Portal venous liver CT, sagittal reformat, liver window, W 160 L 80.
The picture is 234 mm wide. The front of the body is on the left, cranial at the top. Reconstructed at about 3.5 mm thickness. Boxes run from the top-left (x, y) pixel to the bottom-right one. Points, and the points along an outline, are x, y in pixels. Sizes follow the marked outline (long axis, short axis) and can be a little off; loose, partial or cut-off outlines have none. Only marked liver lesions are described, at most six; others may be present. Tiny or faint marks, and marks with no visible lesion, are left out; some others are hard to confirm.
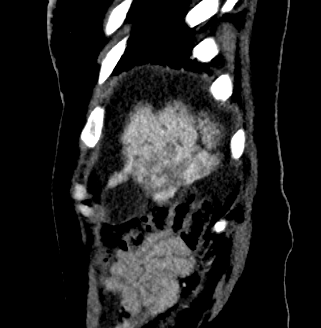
- Findings: There is a lesion in the right hepatic lobe.
- Position: (154, 172).
- Impression: Lesion in the right hepatic lobe on this plane.